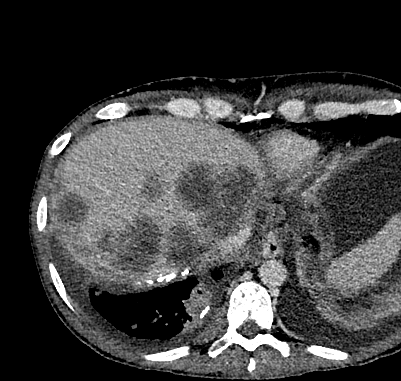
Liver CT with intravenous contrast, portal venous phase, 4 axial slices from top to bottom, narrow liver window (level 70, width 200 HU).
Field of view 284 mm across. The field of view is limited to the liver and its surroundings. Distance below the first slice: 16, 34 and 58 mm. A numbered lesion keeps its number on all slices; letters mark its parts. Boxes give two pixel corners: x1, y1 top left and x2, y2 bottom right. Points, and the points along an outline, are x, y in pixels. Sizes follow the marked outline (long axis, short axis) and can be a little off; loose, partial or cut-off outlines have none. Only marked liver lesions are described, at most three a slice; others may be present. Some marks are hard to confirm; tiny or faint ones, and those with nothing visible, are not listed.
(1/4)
There are three marked areas on this slice; they are parts of two liver lesions. (1a) Large hypoattenuating, poorly enhancing part in the liver, at (223, 199). (2) 25 by 24 mm rounded poorly enhancing, hypoattenuating lesion in the right liver lobe, within x1=54 y1=193 x2=88 y2=226. (1b) 18 by 14 mm hypoattenuating, poorly enhancing part in the right lobe, within x1=142 y1=174 x2=162 y2=199. Part 1a's attenuation is about 40 HU; the adjacent liver is about 80 HU. Its outline is notched, as when neighboring lesions touch.
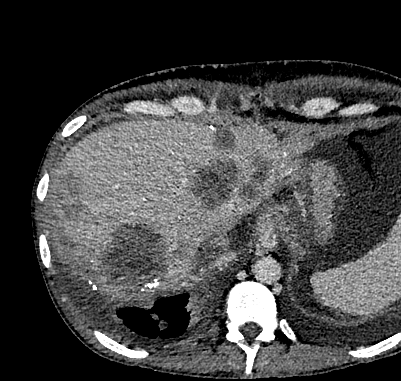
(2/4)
There are four marked areas on this slice; they are parts of three liver lesions. (1a) Large poorly enhancing, hypoattenuating part, mostly in the right hepatic lobe, at (137, 255). (1b) Lobulated poorly enhancing, hypoattenuating part mainly in the left lobe, 60 by 34 mm overall, within x1=191 y1=152 x2=270 y2=210. (2) Lobulated faintly hypoattenuating mass in the right hepatic lobe, at (72, 206). Part 1a is hypoattenuating to the liver parenchyma by about 35 HU (40 versus 75 HU). Its outline is notched, as when neighboring lesions touch.
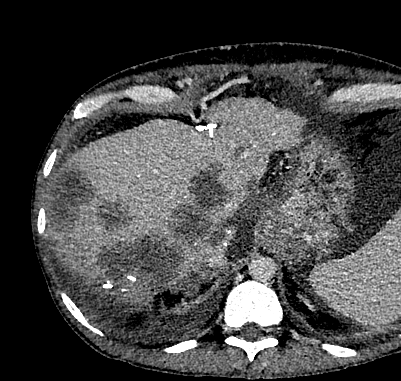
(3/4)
This slice shows four marked areas, which belong to three liver lesions. (1a) Hypoattenuating part, 113 by 45 mm overall, mainly in the right lobe, outline 211,164 222,168 221,178 230,195 225,203 210,211 210,233 183,248 183,262 177,278 164,285 148,280 134,280 122,287 112,283 97,262 99,253 106,247 138,237 169,238 172,212 179,205 193,200 191,178. (2) 48 by 33 mm poorly enhancing, hypoattenuating lesion in the right liver lobe, within x1=46 y1=166 x2=95 y2=231. (1b) 25 by 21 mm poorly enhancing, hypoattenuating part in the right hepatic lobe, within x1=97 y1=201 x2=130 y2=229. Part 1a is hypoattenuating to the liver parenchyma by about 40 HU (40 versus 80 HU). Its outline is notched, as when neighboring lesions touch.
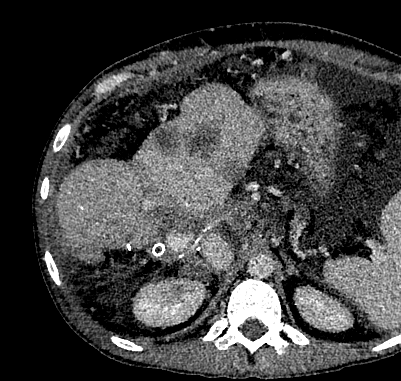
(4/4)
Two marked liver lesions are seen on this slice. (3) 49 by 25 mm hypoattenuating, poorly enhancing mass lesion in the liver, within x1=151 y1=124 x2=219 y2=158. (1) Rounded hypoattenuating lesion in the left liver lobe, at (231, 170). This slice passes near its lower end. Lesion 3 is hypoattenuating to the liver parenchyma by about 35 HU (45 versus 80 HU).
Summary: Five marked liver lesions are seen on these slices in both lobes.